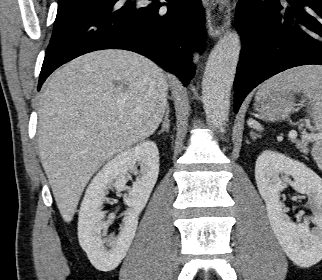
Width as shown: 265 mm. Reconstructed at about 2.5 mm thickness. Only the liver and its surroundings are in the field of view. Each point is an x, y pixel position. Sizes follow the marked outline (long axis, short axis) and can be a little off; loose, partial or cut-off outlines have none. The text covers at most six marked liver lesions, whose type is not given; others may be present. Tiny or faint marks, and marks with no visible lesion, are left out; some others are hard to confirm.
Abdominal CT, coronal reformat, abdominal window (level 60, width 360 HU).
FINDINGS: There is a hypoattenuating focal lesion in the right lobe, measuring about 14 by 7 mm. Its attenuation is about 60 HU; the adjacent liver is about 110 HU. It lies at (124, 86).
Summary: Hypoattenuating focal lesion in the right lobe, 1.4 cm on this plane.